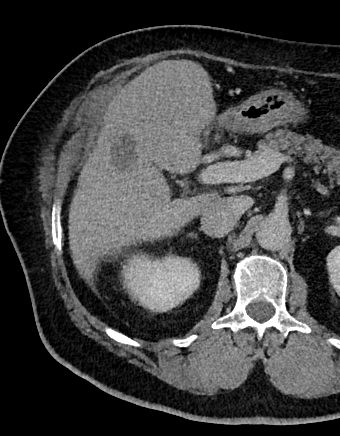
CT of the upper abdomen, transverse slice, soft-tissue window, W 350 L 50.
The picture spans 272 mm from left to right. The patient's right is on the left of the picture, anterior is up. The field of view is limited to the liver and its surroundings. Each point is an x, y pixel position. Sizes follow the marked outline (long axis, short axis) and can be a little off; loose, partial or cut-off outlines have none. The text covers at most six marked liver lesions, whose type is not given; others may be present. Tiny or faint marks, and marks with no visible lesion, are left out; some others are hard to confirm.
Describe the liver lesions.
There is a hypoattenuating mass lesion in the right liver lobe. It is larger on the slices above.
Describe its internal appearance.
It is hypoattenuating to the liver parenchyma by about 35 HU (25 versus 60 HU).
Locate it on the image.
Position: (123, 149).